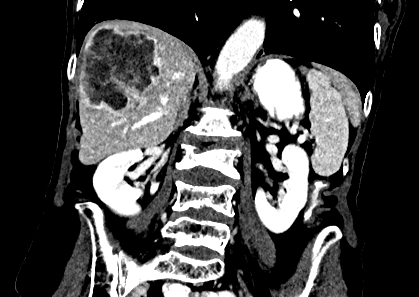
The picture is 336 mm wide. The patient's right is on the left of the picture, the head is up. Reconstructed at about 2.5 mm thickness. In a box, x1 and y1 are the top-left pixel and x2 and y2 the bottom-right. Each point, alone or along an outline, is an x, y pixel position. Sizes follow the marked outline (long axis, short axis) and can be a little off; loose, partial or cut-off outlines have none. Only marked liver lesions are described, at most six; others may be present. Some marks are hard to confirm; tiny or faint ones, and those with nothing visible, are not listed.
CT of the liver, coronal reconstruction, liver window.
On this image: Hypoattenuating lesion in the right hepatic lobe, about 70 x 60 mm. It is hypoattenuating to the liver parenchyma by about 70 HU (55 versus 125 HU). It is heterogeneous, ranging from about 30 to 95 HU. Its margin is well defined. Position: x1=83 y1=28 x2=157 y2=109.
Impression: Hypoattenuating lesion in the right hepatic lobe, 7.0 cm on this plane.